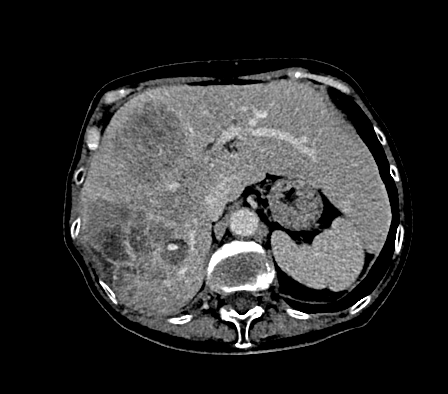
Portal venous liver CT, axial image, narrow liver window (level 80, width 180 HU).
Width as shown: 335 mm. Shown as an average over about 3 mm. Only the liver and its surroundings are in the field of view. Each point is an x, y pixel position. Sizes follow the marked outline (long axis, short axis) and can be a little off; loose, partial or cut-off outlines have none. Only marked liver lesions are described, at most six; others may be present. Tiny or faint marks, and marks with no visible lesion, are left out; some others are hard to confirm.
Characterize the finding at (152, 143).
Round hypoattenuating mass in the liver, about 62 by 52 mm. Its attenuation is about 70 HU; the adjacent liver is about 90 HU.
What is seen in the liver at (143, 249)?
Mildly hypoattenuating mass in the right liver lobe, about 86 by 61 mm. It is hypoattenuating to the liver parenchyma by about 15 HU (65 versus 80 HU). It is partially enhancing, ranging from about 35 to 90 HU.